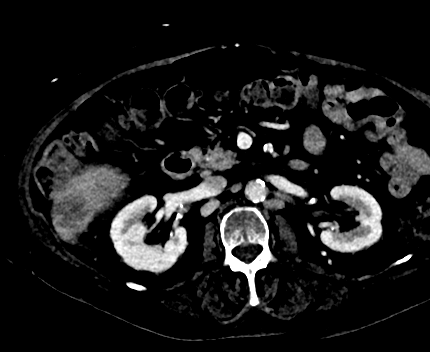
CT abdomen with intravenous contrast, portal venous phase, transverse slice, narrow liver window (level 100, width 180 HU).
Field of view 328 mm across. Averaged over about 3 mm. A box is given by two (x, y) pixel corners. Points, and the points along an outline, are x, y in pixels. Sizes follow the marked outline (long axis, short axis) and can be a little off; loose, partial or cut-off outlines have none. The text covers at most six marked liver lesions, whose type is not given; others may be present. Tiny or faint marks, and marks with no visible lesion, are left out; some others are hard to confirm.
On this image: This slice shows two marked areas that join into one lesion outside it. (1a) Hypoattenuating part in the right lobe, at (74, 211). It is larger on the slices above. (1b) Slightly hypoattenuating part in the right lobe, at (109, 193). It is larger on the slices above. Part 1a's attenuation is about 70 HU; the adjacent liver is about 95 HU.